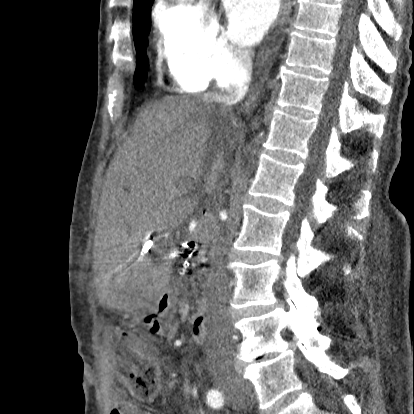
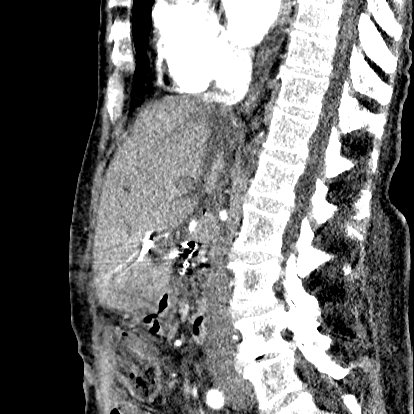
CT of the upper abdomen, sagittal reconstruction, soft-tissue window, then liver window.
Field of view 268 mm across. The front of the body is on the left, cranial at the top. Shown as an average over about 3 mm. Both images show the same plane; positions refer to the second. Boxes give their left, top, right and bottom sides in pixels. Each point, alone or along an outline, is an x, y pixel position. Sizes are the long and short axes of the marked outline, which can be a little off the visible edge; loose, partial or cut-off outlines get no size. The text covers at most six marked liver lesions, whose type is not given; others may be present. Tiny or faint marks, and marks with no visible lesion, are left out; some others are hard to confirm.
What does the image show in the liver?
There is a lesion in the liver.
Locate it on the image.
Position: (184, 182).